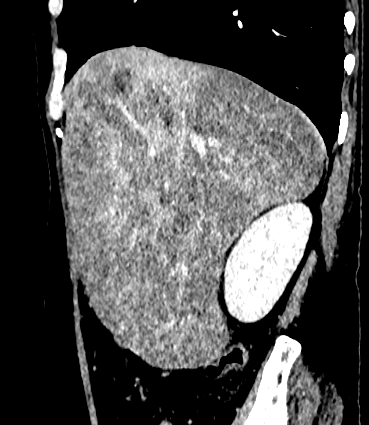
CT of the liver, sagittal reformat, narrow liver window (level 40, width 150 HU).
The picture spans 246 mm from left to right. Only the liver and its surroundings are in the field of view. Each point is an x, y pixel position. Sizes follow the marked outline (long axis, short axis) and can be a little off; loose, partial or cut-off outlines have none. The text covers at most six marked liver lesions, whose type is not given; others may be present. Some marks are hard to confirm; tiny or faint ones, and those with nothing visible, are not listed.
Large hypoattenuating lesion in the liver. It is hypoattenuating to the liver parenchyma by about 20 HU (45 versus 65 HU). Its outline is notched, as when neighboring lesions touch. Position: (104, 94).